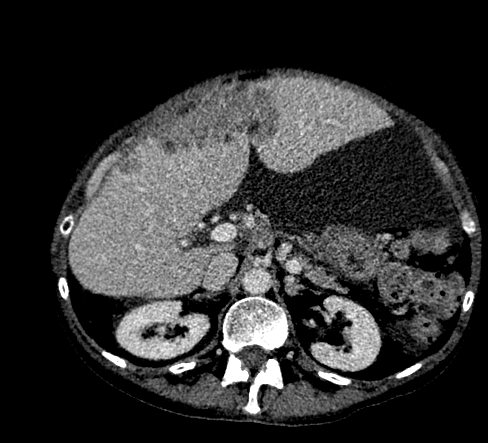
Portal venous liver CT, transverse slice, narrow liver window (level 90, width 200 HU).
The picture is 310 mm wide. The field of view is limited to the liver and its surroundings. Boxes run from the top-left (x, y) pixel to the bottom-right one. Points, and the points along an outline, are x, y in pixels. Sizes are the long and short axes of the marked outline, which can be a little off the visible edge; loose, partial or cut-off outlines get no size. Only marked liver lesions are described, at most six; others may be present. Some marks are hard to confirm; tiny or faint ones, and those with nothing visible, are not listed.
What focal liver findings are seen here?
This slice shows two marked liver lesions. (1) Large hypoattenuating mass mostly in the left hepatic lobe, at (219, 118). (2) 13 x 10 mm hypoattenuating lesion in the liver, within (120, 159) to (139, 173).
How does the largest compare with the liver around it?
Lesion 1's attenuation is about 75 HU; the adjacent liver is about 105 HU.